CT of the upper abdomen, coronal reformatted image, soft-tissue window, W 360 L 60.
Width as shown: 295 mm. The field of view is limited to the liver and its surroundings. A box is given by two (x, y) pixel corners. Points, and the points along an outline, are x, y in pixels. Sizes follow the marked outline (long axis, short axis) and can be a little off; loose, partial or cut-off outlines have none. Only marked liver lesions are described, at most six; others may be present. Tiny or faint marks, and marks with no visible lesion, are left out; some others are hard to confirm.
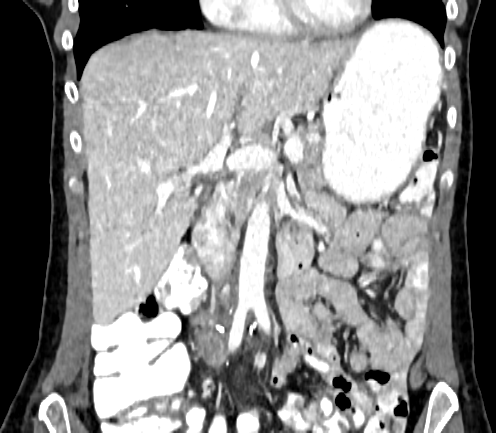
Description: No focal liver lesion is marked on this plane. The liver measures about 155 HU.